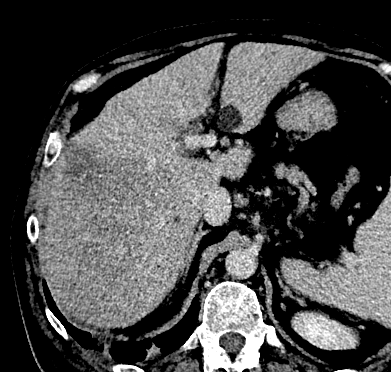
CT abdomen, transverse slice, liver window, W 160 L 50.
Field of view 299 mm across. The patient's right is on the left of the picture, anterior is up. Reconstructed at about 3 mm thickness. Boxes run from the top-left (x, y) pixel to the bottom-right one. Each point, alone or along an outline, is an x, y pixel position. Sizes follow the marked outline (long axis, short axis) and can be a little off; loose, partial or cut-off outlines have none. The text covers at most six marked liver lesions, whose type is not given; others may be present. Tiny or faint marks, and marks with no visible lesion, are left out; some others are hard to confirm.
Description: This slice shows three marked liver lesions. (1) Large faintly hypoattenuating lesion mainly in the right lobe, at (108, 181). (2) Round hypoattenuating focal lesion, 20 by 18 mm, in the left liver lobe, within (218, 105) to (241, 130). (3) Hypoattenuating focal lesion, 4 mm, in the liver, within (174, 217) to (179, 221). Lesion 3 is too small to characterize. Lesion 1's attenuation is about 45 HU; the adjacent liver is about 60 HU.
IMPRESSION: Three liver lesions in both lobes on this slice. All are hypoattenuating to the liver.